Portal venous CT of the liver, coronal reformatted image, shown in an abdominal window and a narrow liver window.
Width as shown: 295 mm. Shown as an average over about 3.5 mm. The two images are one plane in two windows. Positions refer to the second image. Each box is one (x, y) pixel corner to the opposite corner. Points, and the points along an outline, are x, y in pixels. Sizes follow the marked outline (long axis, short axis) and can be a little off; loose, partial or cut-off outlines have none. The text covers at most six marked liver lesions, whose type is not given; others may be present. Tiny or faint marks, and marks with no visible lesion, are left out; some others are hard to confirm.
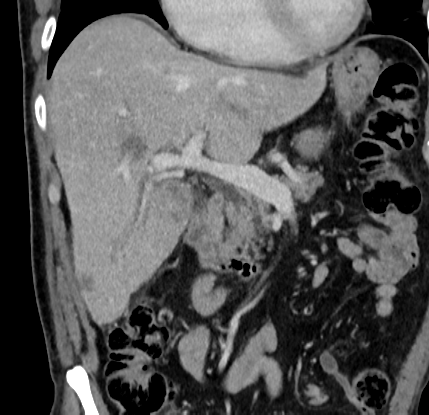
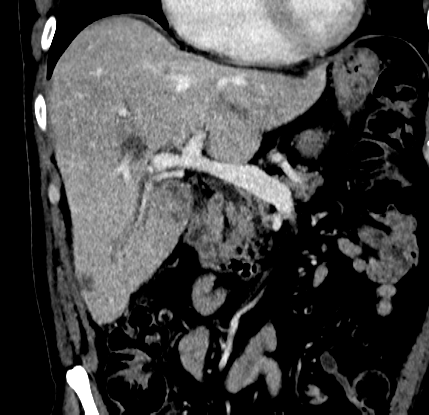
On this image: Three focal liver lesions are marked on this plane. (1) Slightly hypoattenuating focal lesion in the liver, at (174, 194). Only its margin lies in this plane. (2) 20 by 18 mm poorly enhancing, hypoattenuating lesion in the right hepatic lobe, within (120, 134) to (147, 160). (3) Rounded poorly enhancing, hypoattenuating lesion, 10 by 10 mm, in the right lobe, within (80, 276) to (93, 288). Lesion 1's attenuation is about 70 HU; the adjacent liver is about 85 HU.
Conclusion: Three liver lesions on this plane. All are hypoattenuating to the liver.